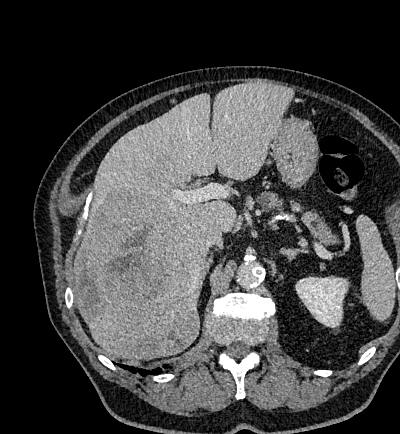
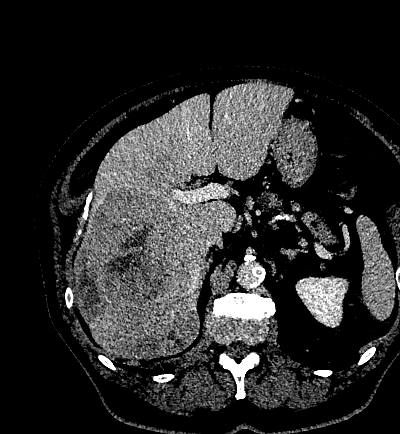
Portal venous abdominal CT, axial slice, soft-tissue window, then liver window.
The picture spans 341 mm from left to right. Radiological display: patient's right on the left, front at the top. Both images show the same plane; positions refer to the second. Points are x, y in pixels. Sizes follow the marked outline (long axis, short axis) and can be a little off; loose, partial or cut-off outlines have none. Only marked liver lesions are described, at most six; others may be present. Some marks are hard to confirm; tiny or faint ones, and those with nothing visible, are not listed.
On this image: Large faintly hypoattenuating mass mostly in the right hepatic lobe. Its attenuation is about 75 HU; the adjacent liver is about 90 HU. Position: (134, 298).
Conclusion: Large faintly hypoattenuating mass mostly in the right hepatic lobe on this slice.